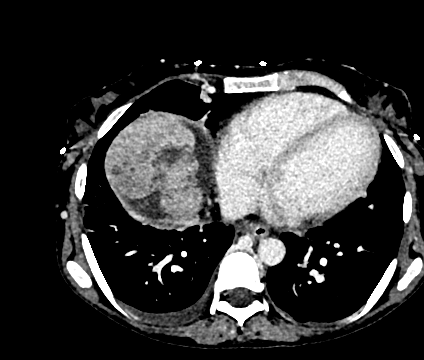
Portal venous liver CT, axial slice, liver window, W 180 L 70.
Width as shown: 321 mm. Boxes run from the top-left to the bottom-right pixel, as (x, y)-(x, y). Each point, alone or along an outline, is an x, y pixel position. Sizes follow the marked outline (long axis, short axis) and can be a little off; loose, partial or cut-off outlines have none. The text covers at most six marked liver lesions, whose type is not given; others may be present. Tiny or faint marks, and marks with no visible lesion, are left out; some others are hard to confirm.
- Findings: There is a large lesion mostly in the right hepatic lobe. This slice passes near its upper end.
- Position: (130, 181).
- Impression: Large lesion mostly in the right hepatic lobe.